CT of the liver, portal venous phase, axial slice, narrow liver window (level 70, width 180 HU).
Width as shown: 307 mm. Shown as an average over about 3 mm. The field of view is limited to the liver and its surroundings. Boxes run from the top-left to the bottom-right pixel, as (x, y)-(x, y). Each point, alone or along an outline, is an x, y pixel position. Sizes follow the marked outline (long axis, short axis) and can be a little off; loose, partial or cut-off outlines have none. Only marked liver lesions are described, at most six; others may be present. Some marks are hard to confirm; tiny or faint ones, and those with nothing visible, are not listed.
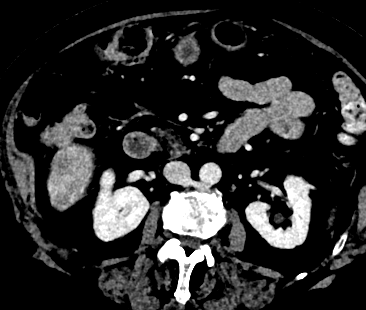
This slice shows two marked liver lesions. (1) Hypoattenuating lesion, 15 by 13 mm, in the right hepatic lobe, outline (59, 156) (66, 157) (69, 162) (69, 167) (66, 172) (59, 172) (55, 168) (55, 160). (2) Hypoattenuating focal lesion in the right lobe, at (62, 200). It is larger on the slices above. Lesion 1's attenuation is about 65 HU; the adjacent liver is about 90 HU.